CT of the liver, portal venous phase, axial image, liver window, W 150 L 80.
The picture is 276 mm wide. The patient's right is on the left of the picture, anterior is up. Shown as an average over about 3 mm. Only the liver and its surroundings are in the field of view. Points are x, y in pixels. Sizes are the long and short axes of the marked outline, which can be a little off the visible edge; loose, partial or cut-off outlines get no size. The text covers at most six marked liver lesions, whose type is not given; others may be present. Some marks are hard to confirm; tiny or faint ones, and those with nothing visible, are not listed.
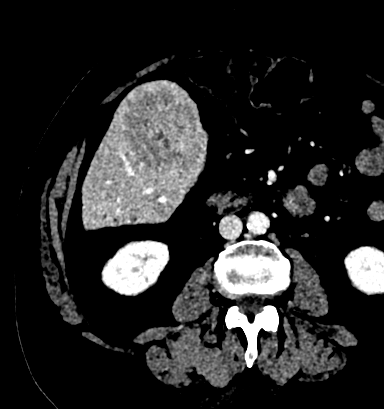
A large slightly hypoattenuating lesion is seen in the liver. Its attenuation is about 85 HU; the adjacent liver is about 100 HU. Position: (154, 123).